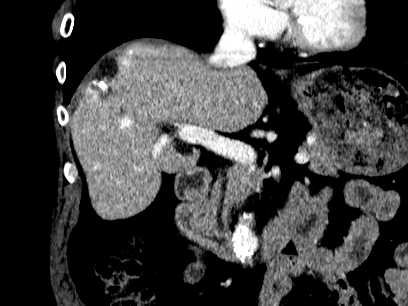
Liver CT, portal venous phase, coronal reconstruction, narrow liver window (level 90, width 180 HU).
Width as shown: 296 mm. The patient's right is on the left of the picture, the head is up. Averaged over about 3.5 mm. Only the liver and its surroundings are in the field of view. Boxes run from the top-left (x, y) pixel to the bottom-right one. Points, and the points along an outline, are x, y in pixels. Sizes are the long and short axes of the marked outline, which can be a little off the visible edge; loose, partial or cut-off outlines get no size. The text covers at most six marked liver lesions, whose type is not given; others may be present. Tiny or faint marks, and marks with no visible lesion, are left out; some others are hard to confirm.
On this image: This plane shows a heterogeneous lesion in the right liver lobe, subcapsular. It is heterogeneous, ranging from about 5 to 165 HU. It may consist of adjoining lesions. A markedly hyperattenuating focus of over 300 HU lies within it at (102, 85). Location on the image: (108, 68).
Summary: Heterogeneous lesion in the right liver lobe on this plane.